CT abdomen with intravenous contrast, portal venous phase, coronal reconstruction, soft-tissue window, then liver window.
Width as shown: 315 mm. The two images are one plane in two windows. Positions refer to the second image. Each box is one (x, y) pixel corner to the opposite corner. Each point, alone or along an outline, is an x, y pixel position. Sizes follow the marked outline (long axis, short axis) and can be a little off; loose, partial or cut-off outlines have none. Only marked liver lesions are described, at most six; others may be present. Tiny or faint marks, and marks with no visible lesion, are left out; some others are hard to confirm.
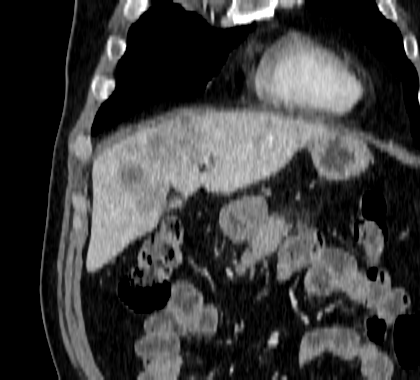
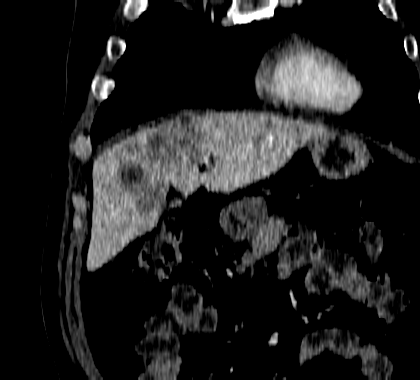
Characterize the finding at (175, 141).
Hypoattenuating mass lesion in the liver, about 83 x 46 mm overall. It is hypoattenuating to the liver parenchyma by about 30 HU (75 versus 105 HU). It shows heterogeneous contrast enhancement, from about 40 to 105 HU. Its outline is notched, as when neighboring lesions touch.
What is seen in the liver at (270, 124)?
Hypoattenuating lesion in the left liver lobe. It is hypoattenuating to the liver parenchyma by about 25 HU (80 versus 105 HU).